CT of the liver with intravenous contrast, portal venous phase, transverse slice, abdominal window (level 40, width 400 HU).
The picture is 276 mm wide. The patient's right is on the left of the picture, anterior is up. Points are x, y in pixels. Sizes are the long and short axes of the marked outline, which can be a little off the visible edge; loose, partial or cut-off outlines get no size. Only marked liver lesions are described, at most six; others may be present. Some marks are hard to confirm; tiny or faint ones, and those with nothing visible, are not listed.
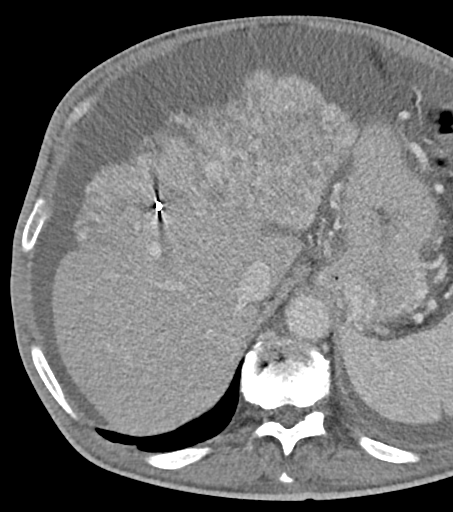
There is a large lobulated lesion with heterogeneous enhancement mostly in the left hepatic lobe. It ranges from about 45 to 110 HU. Its outline is notched, as when neighboring lesions touch. Position: (258, 173).